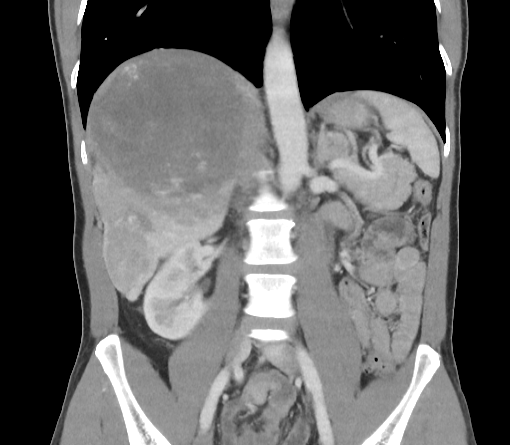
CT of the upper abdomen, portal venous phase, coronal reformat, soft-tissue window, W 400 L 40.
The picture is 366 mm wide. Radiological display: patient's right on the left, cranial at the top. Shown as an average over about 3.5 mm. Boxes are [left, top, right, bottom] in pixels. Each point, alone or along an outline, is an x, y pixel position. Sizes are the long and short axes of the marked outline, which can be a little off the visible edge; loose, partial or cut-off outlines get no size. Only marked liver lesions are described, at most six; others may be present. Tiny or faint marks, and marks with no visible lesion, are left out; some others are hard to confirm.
Description: Round hypoattenuating mass mainly in the right lobe, about 127 by 109 mm. Its attenuation is about 45 HU; the adjacent liver is about 85 HU. It enhances only in part, measuring from about 30 to 85 HU. Position: [89, 49, 242, 222].
Conclusion: Round hypoattenuating mass mainly in the right lobe, up to 12.7 cm here.